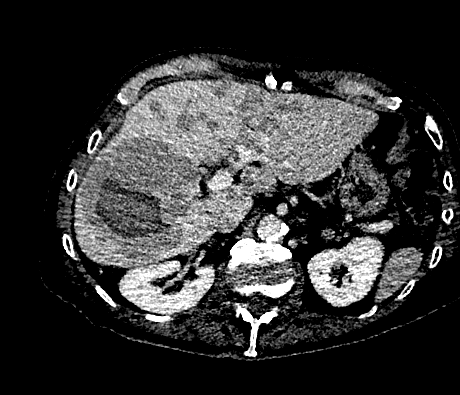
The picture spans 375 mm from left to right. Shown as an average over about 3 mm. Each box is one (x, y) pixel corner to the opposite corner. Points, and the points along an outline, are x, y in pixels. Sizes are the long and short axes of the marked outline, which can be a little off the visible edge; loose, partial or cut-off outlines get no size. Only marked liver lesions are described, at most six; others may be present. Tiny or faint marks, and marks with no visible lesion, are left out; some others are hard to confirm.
CT abdomen, portal venous phase, axial slice, liver window, W 160 L 90.
On this image: There are six marked areas on this slice; they are parts of five liver lesions. (1) Large hypoattenuating lesion mostly in the right hepatic lobe, at (140, 190). (2) Slightly hypoattenuating mass lesion, in the left liver lobe, at (258, 113). (3a) Lobulated hypoattenuating part in the liver, at (185, 122). (3b) 16 x 10 mm ovoid hypoattenuating part in the left lobe, within (214, 82) to (231, 96). (4) Hypoattenuating focal lesion in the liver, at (155, 106). (5) Hypoattenuating lesion, 9 x 7 mm, in the left hepatic lobe, within (207, 121) to (216, 129). At this size, lesion 5 is too small to characterize. Lesion 1 measures about 80 HU against about 110 HU in the liver around it. It shows heterogeneous contrast enhancement, from about 40 to 105 HU.
IMPRESSION: Multiple liver lesions in both lobes. All are hypoattenuating to the liver.